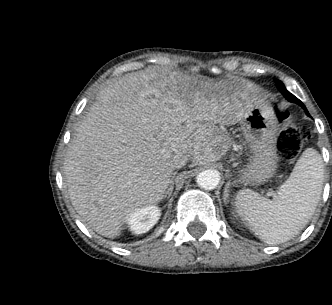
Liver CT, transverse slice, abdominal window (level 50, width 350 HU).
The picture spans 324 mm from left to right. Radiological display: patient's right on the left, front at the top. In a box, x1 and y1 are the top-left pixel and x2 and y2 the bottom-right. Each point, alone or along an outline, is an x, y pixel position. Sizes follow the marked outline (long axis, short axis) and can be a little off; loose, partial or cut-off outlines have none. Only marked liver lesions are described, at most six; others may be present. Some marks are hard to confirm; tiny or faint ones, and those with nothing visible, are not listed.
One marked liver lesion appears as three separate parts on this slice. (1a) Large lobulated hypoattenuating part in the left hepatic lobe, at (185, 88). (1b) Hypoattenuating part, in the liver, at (151, 96). (1c) Hypoattenuating part in the left lobe, at (171, 106). Part 1a is hypoattenuating to the liver parenchyma by about 25 HU (55 versus 80 HU). Its outline is notched, as when neighboring lesions touch.